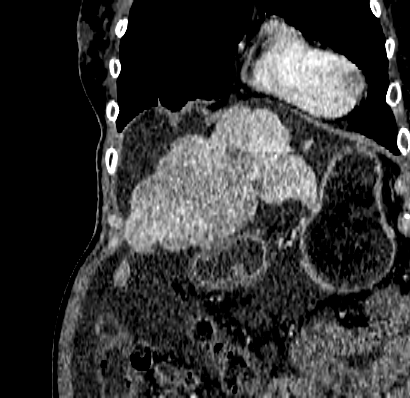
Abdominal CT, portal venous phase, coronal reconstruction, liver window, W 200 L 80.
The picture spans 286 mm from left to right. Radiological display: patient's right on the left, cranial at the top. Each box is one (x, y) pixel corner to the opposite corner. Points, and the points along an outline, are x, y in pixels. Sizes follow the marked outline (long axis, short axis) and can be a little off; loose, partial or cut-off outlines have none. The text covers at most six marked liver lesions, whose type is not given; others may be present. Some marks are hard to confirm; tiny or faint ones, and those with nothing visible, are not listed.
FINDINGS: This plane shows a hypoattenuating lesion in the left lobe. It is hypoattenuating to the liver parenchyma by about 20 HU (85 versus 105 HU). It shows heterogeneous contrast enhancement, from about 55 to 110 HU. Position: (239, 168).
Summary: Hypoattenuating lesion in the left lobe.